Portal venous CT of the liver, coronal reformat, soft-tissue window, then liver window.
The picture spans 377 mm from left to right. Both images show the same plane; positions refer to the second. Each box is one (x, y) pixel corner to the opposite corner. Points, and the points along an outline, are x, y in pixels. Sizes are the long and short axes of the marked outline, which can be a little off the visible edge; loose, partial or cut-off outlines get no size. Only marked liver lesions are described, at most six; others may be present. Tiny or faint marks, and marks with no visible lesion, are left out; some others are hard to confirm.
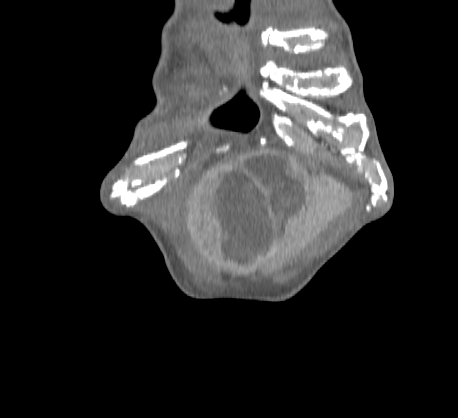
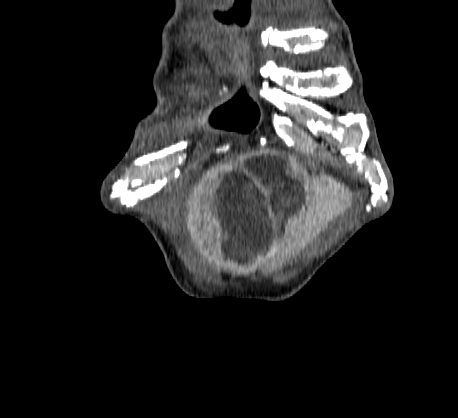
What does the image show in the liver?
Poorly enhancing, hypoattenuating lesion in the left liver lobe, about 10.1 x 7.3 cm.
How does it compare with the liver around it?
It measures about 35 HU against about 85 HU in the liver around it.
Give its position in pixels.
Its outline runs through 240,158 296,158 294,167 302,170 297,186 304,190 300,211 284,221 283,230 275,234 267,252 257,254 249,264 235,264 232,252 226,259 221,224 210,206 217,186 211,175 217,175 218,168 242,168.